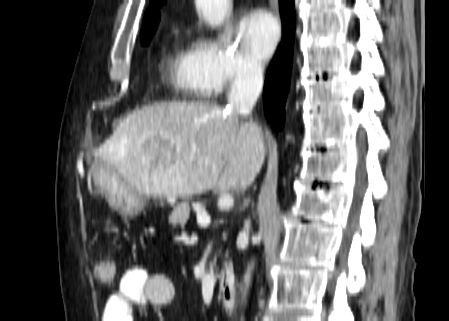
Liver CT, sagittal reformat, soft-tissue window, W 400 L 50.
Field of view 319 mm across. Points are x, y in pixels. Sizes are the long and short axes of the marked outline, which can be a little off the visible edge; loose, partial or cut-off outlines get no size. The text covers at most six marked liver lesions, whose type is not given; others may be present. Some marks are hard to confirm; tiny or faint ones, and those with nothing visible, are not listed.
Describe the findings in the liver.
Rounded hypoattenuating focal lesion in the left lobe, about 29 x 25 mm.
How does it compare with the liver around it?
Its attenuation is about 115 HU; the adjacent liver is about 140 HU.